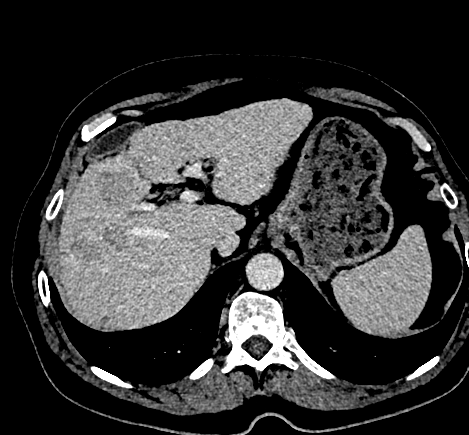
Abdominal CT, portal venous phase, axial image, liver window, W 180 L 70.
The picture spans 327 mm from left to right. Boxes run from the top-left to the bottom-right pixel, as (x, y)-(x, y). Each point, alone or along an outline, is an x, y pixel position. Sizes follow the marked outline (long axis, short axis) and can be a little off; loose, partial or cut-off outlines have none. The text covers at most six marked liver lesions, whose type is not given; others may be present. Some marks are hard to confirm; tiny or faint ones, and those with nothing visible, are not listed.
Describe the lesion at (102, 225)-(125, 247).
Round mildly hypoattenuating focal lesion in the right hepatic lobe, about 17 x 16 mm. It measures about 75 HU against about 90 HU in the liver around it.
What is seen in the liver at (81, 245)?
Slightly hypoattenuating focal lesion in the right liver lobe. This slice passes near its lower end. It measures about 75 HU against about 90 HU in the liver around it.
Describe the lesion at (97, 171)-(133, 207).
Round mildly hypoattenuating focal lesion in the right lobe, about 28 x 26 mm. It is hypoattenuating to the liver parenchyma by about 10 HU (80 versus 90 HU).